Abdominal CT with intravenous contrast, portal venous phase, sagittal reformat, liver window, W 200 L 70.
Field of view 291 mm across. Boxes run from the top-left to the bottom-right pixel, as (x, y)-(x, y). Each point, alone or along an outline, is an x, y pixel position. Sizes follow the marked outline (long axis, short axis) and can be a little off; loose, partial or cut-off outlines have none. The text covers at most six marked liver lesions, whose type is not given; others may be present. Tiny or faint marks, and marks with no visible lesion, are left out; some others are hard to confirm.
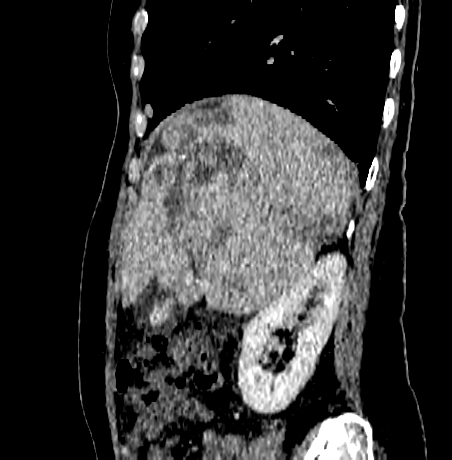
{"findings": "There are four marked areas on this plane; they are parts of three liver lesions. (1a) Large hypoattenuating part mainly in the right lobe, at (202, 150). (2) Hypoattenuating mass in the right liver lobe, at (308, 227). (1b) Hypoattenuating, poorly enhancing part, in the right lobe, at (220, 238). (3) Hypoattenuating lesion, in the right liver lobe, at (234, 287).", "appearance": "Part 1a measures about 60 HU against about 90 HU in the liver around it. It is partially enhancing, ranging from about 25 to 95 HU. It may consist of adjoining lesions.", "impression": "Multiple liver lesions in the right lobe. All are hypoattenuating to the liver."}